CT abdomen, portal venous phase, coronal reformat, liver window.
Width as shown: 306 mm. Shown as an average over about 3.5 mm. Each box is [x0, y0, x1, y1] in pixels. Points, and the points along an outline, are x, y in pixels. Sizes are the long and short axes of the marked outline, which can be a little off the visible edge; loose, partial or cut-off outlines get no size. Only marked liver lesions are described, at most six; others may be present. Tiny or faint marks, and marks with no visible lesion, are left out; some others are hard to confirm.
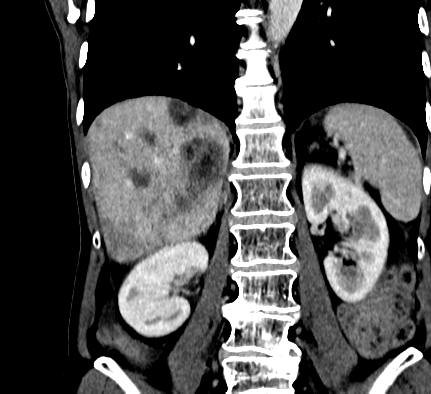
{"findings": "This plane shows four marked areas, which belong to two liver lesions. (1a) 59 x 34 mm poorly enhancing, hypoattenuating part mostly in the right hepatic lobe, outline 196,134 208,134 220,142 225,151 224,170 222,177 217,184 210,188 205,194 194,202 190,208 186,209 185,211 179,211 174,204 174,196 175,193 183,187 183,162 180,154 181,145 192,135. (1b) Hypoattenuating part mostly in the right hepatic lobe, at (183, 114). (1c) 18 x 15 mm poorly enhancing, hypoattenuating part in the right hepatic lobe, outline 136,166 143,166 150,172 151,180 148,187 141,189 135,187 133,184 129,173 131,169 135,168. (2) Ovoid poorly enhancing, hypoattenuating lesion, in the right lobe, at (148, 137). This plane passes near its edge.", "appearance": "Part 1a measures about 55 HU against about 90 HU in the liver around it.", "impression": "Multiple liver lesions in the right lobe. All are hypoattenuating to the liver."}